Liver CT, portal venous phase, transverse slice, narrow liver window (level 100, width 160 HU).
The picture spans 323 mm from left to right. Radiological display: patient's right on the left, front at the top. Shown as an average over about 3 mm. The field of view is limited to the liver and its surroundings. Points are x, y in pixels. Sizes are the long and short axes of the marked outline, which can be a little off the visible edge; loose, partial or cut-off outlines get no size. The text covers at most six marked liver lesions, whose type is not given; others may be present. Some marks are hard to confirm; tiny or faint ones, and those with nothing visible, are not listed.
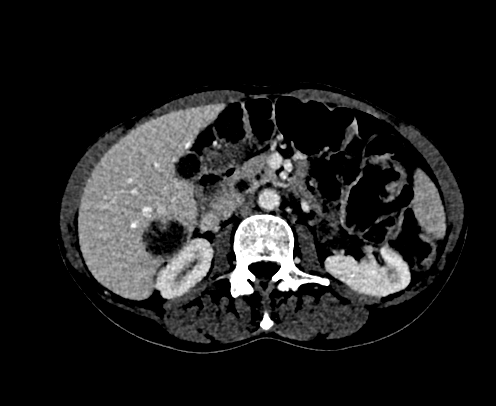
{"findings": "Rounded hypoattenuating lesion in the right lobe, about 30 x 25 mm.", "appearance": "Its attenuation is about 25 HU; the adjacent liver is about 115 HU.", "impression": "Rounded hypoattenuating lesion in the right lobe, up to 3.0 cm here."}